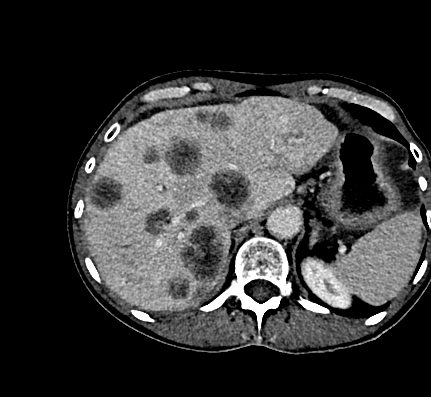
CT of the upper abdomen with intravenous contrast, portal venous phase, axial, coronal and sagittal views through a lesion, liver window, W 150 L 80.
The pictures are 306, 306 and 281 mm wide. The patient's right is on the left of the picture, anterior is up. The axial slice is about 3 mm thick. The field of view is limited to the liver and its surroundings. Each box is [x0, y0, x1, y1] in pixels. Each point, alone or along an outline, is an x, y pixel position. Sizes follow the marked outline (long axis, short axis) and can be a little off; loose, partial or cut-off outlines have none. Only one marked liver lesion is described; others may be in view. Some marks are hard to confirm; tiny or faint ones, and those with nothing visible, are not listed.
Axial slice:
A rounded poorly enhancing, hypoattenuating lesion is seen in the liver; it measures about 31 by 26 mm on this slice. It measures about 40 HU against about 95 HU in the liver around it. Position: [209, 171, 249, 209].
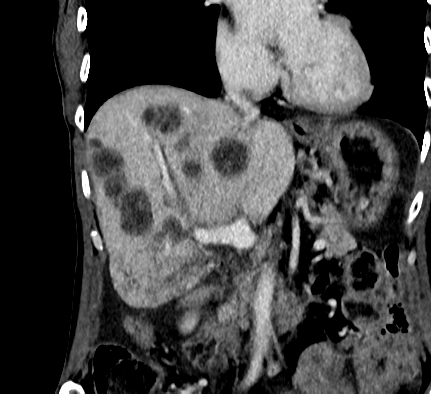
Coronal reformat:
30 by 28 mm. It lies within [210, 137, 249, 178].
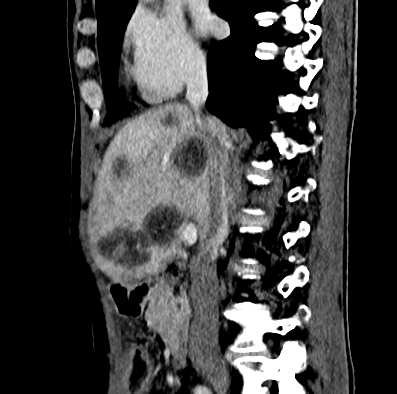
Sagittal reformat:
32 by 26 mm. Position: [171, 135, 209, 178].
Impression: The lesion has a longest axial diameter of 37 mm over all slices, spans 39 mm from top to bottom and holds about 15 mL.